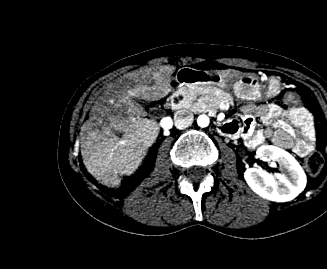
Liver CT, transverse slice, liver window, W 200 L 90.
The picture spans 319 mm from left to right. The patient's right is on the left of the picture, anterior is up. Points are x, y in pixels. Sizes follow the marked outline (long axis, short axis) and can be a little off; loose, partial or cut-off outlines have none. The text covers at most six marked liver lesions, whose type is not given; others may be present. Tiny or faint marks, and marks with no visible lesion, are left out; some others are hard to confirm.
Description: There is a large lobulated hypoattenuating lesion mostly in the right hepatic lobe. It is hypoattenuating to the liver parenchyma by about 25 HU (75 versus 100 HU). It could be a cluster of lesions or two adjacent lesions that have merged. It lies at (116, 108).
Summary: Large lobulated hypoattenuating lesion mostly in the right hepatic lobe.